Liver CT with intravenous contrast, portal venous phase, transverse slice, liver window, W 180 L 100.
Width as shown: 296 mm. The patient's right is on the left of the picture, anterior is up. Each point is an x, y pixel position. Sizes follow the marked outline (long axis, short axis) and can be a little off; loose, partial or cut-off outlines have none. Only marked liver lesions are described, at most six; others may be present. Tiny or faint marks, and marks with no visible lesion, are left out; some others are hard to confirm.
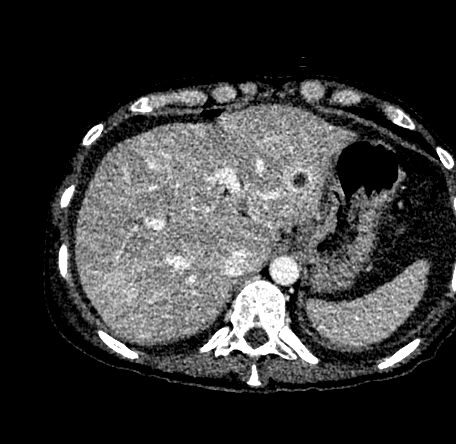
{"findings": "Round hypoattenuating, poorly enhancing lesion in the left hepatic lobe, about 10 x 9 mm.", "appearance": "It measures about 45 HU against about 125 HU in the liver around it. It is well circumscribed.", "position": "(300, 179).", "impression": "Round hypoattenuating, poorly enhancing lesion in the left hepatic lobe, 1.0 cm on this slice."}